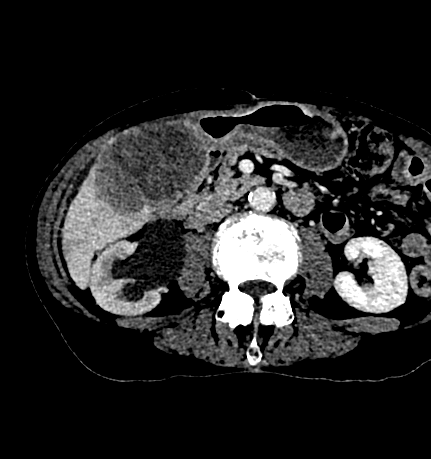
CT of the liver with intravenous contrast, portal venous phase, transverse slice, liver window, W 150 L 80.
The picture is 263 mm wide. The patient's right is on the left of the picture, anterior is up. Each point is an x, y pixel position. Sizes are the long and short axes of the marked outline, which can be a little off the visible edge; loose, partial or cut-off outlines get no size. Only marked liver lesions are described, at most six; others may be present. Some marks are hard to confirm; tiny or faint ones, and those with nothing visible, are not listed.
On this image: There is a hypoattenuating, poorly enhancing mass lesion mostly in the right hepatic lobe, measuring about 74 by 50 mm. It is hypoattenuating to the liver parenchyma by about 45 HU (45 versus 90 HU).
IMPRESSION: Hypoattenuating, poorly enhancing mass lesion mostly in the right hepatic lobe, 7.4 cm on this slice.